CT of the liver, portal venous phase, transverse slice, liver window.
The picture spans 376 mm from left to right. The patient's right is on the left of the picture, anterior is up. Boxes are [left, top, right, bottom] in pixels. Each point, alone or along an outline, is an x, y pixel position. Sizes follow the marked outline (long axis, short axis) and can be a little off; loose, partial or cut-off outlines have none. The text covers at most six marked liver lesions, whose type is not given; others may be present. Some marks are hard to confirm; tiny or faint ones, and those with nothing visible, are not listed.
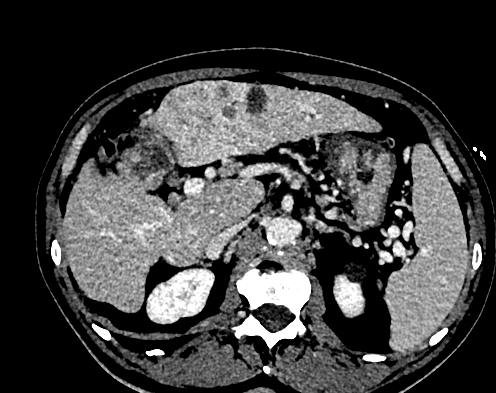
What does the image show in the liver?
One marked liver lesion appears as four separate parts on this slice. (1a) Hypoattenuating part in the right liver lobe, at (150, 159). This slice passes near its lower end. (1b) Ovoid hypoattenuating part in the left liver lobe, at (256, 98). This slice passes near its lower end. (1c) Hypoattenuating part, in the left liver lobe, at (229, 112). This slice passes near its lower end. (1d) Hypoattenuating part in the left hepatic lobe, at (223, 89). This slice passes near its lower end.
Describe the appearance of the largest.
Part 1a's attenuation is about 60 HU; the adjacent liver is about 95 HU. It enhances only in part, measuring from about 30 to 105 HU.